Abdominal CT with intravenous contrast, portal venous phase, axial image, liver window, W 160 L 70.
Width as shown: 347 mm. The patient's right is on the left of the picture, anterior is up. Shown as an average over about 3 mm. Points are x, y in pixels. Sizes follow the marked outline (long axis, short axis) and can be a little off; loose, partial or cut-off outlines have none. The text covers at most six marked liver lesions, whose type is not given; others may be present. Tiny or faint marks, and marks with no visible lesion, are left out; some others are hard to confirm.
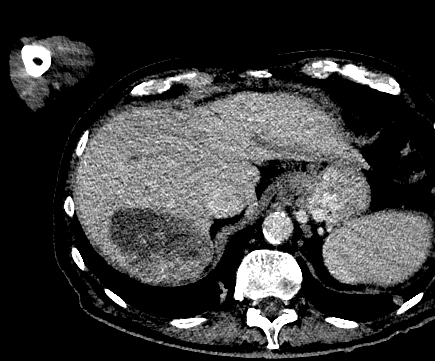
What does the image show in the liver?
Ovoid poorly enhancing, hypoattenuating mass lesion in the right liver lobe, about 8.5 x 5.0 cm.
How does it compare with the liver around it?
Its attenuation is about 40 HU; the adjacent liver is about 75 HU.